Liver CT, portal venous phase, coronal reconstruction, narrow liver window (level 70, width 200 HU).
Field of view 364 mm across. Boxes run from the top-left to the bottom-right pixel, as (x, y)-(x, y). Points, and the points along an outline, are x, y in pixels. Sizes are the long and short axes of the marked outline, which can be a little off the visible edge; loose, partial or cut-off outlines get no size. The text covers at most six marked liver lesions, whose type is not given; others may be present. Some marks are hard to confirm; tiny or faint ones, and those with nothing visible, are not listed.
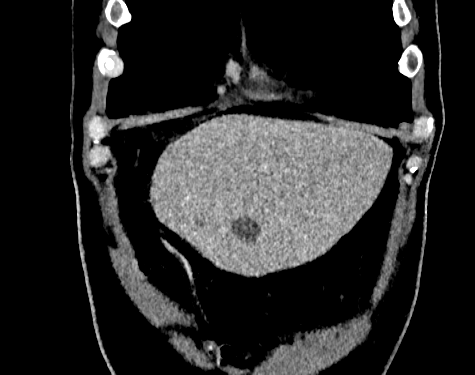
On this image: This plane shows a round poorly enhancing, hypoattenuating lesion in the left lobe, about 23 by 21 mm. Its attenuation is about 40 HU; the adjacent liver is about 90 HU. Outline: (243, 216) (255, 218) (258, 222) (260, 231) (254, 242) (242, 242) (236, 237) (231, 229) (232, 222) (235, 219).
Conclusion: Round poorly enhancing, hypoattenuating lesion, 2.3 cm, in the left lobe.